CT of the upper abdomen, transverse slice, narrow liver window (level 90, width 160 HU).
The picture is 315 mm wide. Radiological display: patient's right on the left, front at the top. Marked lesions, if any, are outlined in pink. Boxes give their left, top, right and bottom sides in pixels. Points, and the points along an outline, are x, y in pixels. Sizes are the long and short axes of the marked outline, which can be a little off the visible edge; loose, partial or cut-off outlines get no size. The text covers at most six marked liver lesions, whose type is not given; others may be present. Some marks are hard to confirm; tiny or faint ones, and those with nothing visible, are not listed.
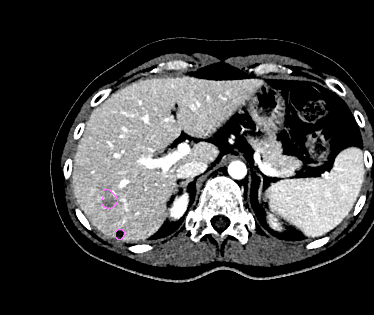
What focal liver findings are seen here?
This slice shows two marked liver lesions. (1) Hypoattenuating lesion, 1.5 x 1.3 cm, in the right liver lobe, toward the back, at (109, 200). (2) 0.8 cm hypoattenuating lesion in the right hepatic lobe, posteriorly, at (119, 234).
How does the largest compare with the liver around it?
Lesion 1 is hypoattenuating to the liver parenchyma by about 30 HU (90 versus 120 HU).